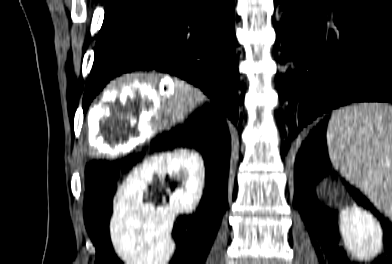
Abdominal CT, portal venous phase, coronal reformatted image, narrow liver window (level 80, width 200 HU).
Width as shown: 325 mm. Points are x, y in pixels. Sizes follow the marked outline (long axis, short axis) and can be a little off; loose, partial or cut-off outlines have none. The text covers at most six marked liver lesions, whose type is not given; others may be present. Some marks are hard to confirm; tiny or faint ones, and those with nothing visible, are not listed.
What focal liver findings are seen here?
Large lesion in the right lobe.
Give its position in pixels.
It lies at (123, 116).